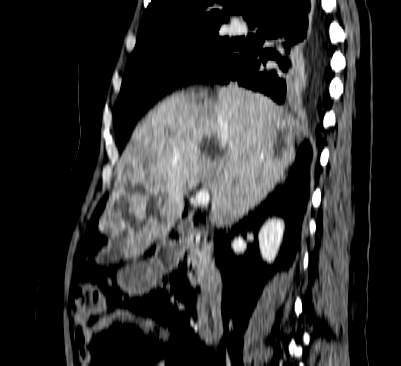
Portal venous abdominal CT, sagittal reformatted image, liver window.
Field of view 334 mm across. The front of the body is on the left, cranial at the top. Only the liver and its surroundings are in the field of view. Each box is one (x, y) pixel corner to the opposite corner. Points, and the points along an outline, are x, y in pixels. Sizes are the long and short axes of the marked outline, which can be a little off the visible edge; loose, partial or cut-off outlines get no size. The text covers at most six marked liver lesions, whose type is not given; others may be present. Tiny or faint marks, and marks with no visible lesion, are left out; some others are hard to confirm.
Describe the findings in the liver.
At least four marked liver lesions are seen on this plane. (1) Large hypoattenuating mass, mostly in the left hepatic lobe, subcapsular, at (137, 208). (2) 26 x 22 mm rounded hypoattenuating lesion in the liver, outline 205,135 217,135 220,143 223,144 224,147 226,147 226,152 222,161 206,161 205,158 201,158 198,147 200,141 202,140 202,138 205,137. (3) Poorly enhancing, hypoattenuating focal lesion, in the liver, at (283, 139). (4) Hypoattenuating focal lesion, in the liver, subcapsular, at (212, 92).
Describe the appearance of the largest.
Lesion 1's attenuation is about 55 HU; the adjacent liver is about 80 HU. It is partially enhancing, ranging from about 20 to 85 HU. It could be a cluster of lesions or two adjacent lesions that have merged.